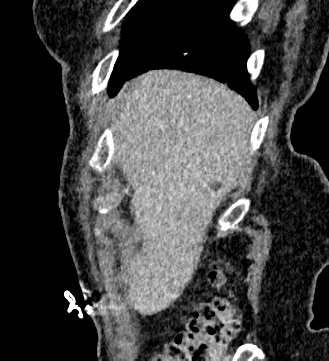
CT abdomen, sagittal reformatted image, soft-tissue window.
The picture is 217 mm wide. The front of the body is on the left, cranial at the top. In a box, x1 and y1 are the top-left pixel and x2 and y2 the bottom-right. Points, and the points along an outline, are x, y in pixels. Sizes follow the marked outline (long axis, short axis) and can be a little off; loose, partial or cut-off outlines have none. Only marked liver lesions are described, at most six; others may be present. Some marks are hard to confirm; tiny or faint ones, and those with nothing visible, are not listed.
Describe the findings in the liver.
This plane shows a hypoattenuating lesion in the right lobe, about 8 mm.
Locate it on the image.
Position: x1=210 y1=180 x2=221 y2=190.